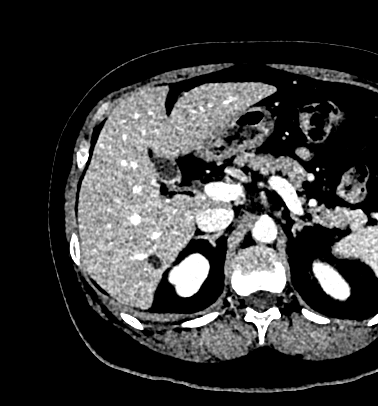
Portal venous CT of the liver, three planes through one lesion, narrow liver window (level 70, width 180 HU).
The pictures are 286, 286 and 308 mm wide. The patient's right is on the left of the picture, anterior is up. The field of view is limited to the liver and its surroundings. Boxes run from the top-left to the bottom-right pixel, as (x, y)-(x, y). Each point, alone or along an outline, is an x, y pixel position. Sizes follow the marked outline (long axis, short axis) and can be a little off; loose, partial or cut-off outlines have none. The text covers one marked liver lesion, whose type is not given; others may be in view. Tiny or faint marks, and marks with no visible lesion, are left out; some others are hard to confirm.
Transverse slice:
This slice shows an oval hypoattenuating lesion in the right liver lobe, toward the back, about 12 x 9 mm. It is hypoattenuating to the liver parenchyma by about 85 HU (15 versus 100 HU). It is well circumscribed. Outline: (151, 255) (155, 255) (161, 260) (160, 267) (154, 268) (149, 263) (148, 258).
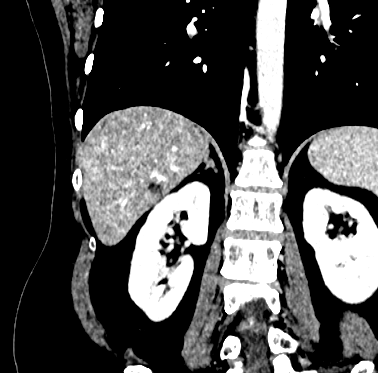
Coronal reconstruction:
11 x 9 mm. Its outline runs through (150, 182) (159, 183) (161, 186) (161, 190) (159, 193) (151, 192) (148, 188).
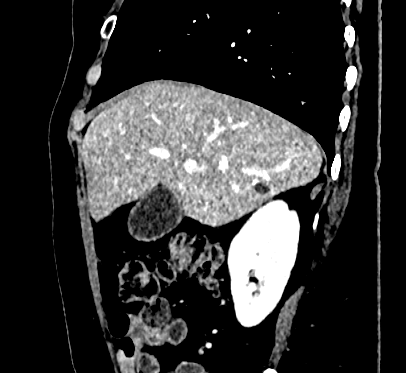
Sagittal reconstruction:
11 x 9 mm. Its edge follows (258, 182) (265, 183) (268, 187) (267, 192) (257, 192) (255, 186).
Conclusion: The lesion has a longest axial diameter of 12 mm over all slices, spans 9 mm from top to bottom and holds about 0.53 mL.